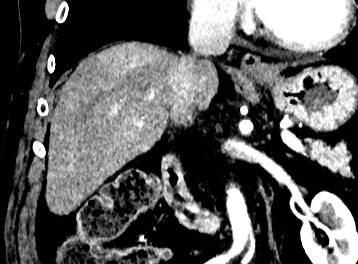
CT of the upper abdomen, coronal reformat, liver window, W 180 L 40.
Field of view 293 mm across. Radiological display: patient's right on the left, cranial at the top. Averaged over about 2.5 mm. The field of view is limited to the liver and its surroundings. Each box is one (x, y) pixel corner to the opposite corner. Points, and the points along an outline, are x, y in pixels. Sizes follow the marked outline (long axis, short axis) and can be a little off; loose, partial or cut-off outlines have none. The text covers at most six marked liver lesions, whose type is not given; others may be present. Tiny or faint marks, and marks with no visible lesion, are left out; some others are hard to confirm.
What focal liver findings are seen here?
Hypoattenuating lesion in the right hepatic lobe.
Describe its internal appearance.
Its attenuation is about 45 HU; the adjacent liver is about 65 HU.
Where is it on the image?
It lies at (140, 77).